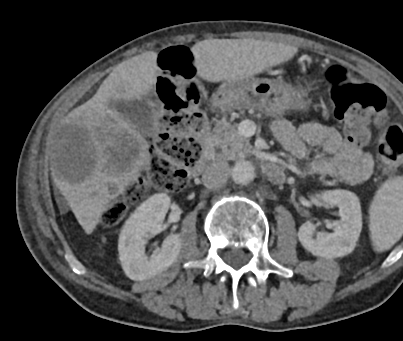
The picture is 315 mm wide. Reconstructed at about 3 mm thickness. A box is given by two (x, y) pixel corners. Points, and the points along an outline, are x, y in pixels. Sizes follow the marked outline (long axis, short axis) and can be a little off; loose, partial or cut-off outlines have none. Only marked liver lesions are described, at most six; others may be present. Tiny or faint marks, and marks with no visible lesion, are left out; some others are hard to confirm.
CT abdomen, portal venous phase, axial image, soft-tissue window, W 360 L 60.
FINDINGS: Two marked liver lesions are seen on this slice. (1) Large hypoattenuating, poorly enhancing mass lesion in the right lobe, at (73, 150). It is larger on the slices above. (2) Hypoattenuating focal lesion, 8 mm, in the right liver lobe, outline (111, 184) (114, 184) (117, 188) (114, 193) (110, 193) (108, 191) (108, 186). At this size, lesion 2 is too small to characterize. Lesion 1's attenuation is about 40 HU; the adjacent liver is about 75 HU.
Conclusion: Two liver lesions in the right lobe on this slice.